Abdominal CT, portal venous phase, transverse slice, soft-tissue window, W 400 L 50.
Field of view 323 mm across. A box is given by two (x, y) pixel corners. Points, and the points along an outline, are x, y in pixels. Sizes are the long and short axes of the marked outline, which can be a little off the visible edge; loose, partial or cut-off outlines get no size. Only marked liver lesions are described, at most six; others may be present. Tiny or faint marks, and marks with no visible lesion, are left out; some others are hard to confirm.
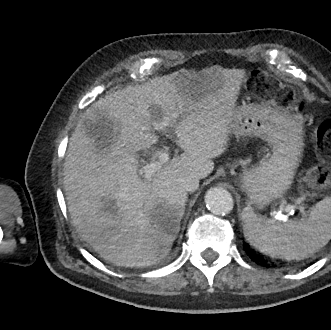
There are five marked areas on this slice; they are parts of four liver lesions. (1) Ovoid hypoattenuating lesion, 5.1 x 3.6 cm, in the left liver lobe, outline (194, 66) (218, 67) (222, 70) (224, 77) (224, 83) (222, 88) (215, 94) (196, 102) (188, 101) (181, 96) (178, 93) (173, 82) (174, 74) (181, 70) (190, 69). (2) Round hypoattenuating mass, 4.6 x 3.9 cm, in the right lobe, outline (95, 108) (99, 108) (107, 111) (113, 117) (118, 120) (121, 124) (120, 136) (118, 140) (112, 147) (110, 152) (104, 154) (96, 153) (93, 151) (91, 146) (91, 142) (82, 130) (81, 126) (82, 121). (3a) Hypoattenuating, poorly enhancing part, 4.8 x 3.3 cm, mostly in the right hepatic lobe, subcapsular, outline (156, 198) (162, 198) (170, 204) (176, 205) (181, 209) (177, 232) (175, 235) (167, 238) (161, 247) (153, 235) (148, 217) (148, 211). (3b) Lobulated hypoattenuating part, in the right liver lobe, posteriorly, at (108, 206). (4) Poorly enhancing, hypoattenuating focal lesion, 1.8 x 1.4 cm, in the liver, outline (153, 104) (156, 104) (160, 106) (163, 113) (162, 118) (158, 121) (154, 121) (151, 119) (148, 110) (149, 107). Lesion 1 measures about 30 HU against about 75 HU in the liver around it.